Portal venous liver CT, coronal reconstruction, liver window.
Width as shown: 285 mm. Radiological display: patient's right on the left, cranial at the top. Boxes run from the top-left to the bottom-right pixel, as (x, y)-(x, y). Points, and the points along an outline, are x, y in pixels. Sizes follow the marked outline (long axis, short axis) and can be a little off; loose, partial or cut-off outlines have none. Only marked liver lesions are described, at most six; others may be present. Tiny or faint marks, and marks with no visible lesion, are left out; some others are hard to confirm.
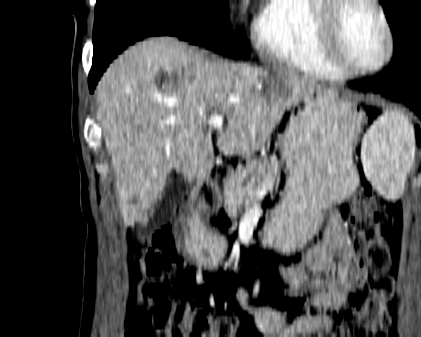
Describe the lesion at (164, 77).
Hypoattenuating lesion in the liver. Only its margin lies in this plane. It is hypoattenuating to the liver parenchyma by about 40 HU (75 versus 115 HU).
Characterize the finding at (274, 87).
Hypoattenuating lesion in the left lobe. It measures about 80 HU against about 110 HU in the liver around it.